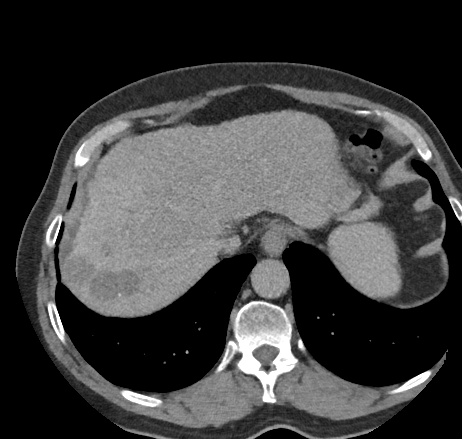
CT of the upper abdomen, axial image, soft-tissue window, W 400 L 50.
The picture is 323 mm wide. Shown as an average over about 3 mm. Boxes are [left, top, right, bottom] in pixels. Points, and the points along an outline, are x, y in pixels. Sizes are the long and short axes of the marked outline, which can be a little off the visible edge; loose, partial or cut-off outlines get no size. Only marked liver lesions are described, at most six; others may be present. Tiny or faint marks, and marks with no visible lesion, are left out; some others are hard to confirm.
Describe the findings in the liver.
This slice shows a lobulated hypoattenuating lesion in the right liver lobe, toward the back, about 5.5 x 2.2 cm overall.
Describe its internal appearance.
It measures about 55 HU against about 85 HU in the liver around it. Its outline is notched, as when neighboring lesions touch.
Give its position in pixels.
It lies within [64, 256, 140, 300].